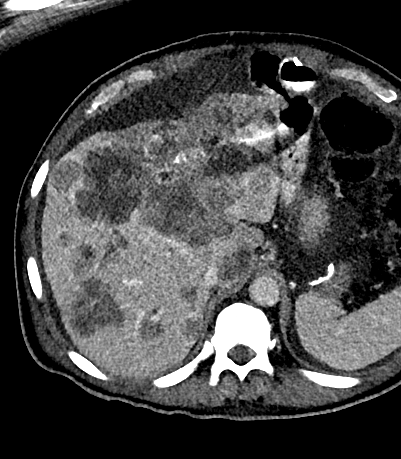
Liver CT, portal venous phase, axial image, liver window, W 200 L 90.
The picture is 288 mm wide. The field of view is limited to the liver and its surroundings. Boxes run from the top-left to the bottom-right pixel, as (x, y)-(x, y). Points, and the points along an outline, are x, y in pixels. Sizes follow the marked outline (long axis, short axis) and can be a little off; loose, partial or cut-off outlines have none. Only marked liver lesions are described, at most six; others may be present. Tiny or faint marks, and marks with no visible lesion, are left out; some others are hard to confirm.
FINDINGS: There are eight marked areas on this slice; they are parts of seven liver lesions. (1a) Large hypoattenuating part, in the liver, at (116, 180). (2) Lobulated hypoattenuating mass lesion, 6.6 x 4.0 cm overall, in the right liver lobe, within (68, 245)-(124, 336). (1b) 3.0 x 2.3 cm poorly enhancing, hypoattenuating part in the liver, within (218, 246)-(252, 281). (3) 1.7 x 1.3 cm hypoattenuating lesion in the right hepatic lobe, posteriorly, within (139, 321)-(162, 338). (4) Round hypoattenuating lesion, 1.4 x 1.3 cm, in the liver, within (185, 320)-(204, 337). (5) Rounded hypoattenuating lesion, 1.2 x 1.0 cm, in the liver, within (181, 288)-(196, 300). Part 1a measures about 60 HU against about 100 HU in the liver around it. It is partially enhancing, ranging from about 30 to 95 HU. It may consist of adjoining lesions.
Summary: Multiple liver lesions in both lobes. All are hypoattenuating to the liver.